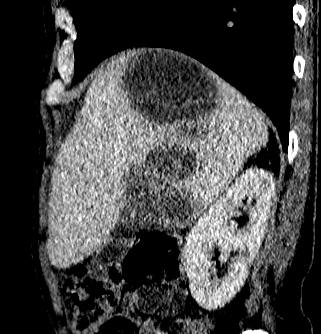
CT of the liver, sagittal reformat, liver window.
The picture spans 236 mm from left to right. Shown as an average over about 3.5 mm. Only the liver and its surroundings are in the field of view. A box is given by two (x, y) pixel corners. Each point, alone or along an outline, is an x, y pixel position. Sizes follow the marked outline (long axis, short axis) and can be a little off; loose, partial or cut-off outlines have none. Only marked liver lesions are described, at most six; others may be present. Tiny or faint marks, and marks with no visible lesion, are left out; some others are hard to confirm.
{"findings": "One marked liver lesion appears as two separate parts on this plane. (1a) 77 by 59 mm ovoid hypoattenuating part mainly in the right lobe, abutting the liver capsule, within (122, 49)-(217, 138). (1b) 72 by 60 mm hypoattenuating part in the right lobe, within (122, 144)-(196, 230).", "appearance": "Part 1a measures about 25 HU against about 85 HU in the liver around it."}